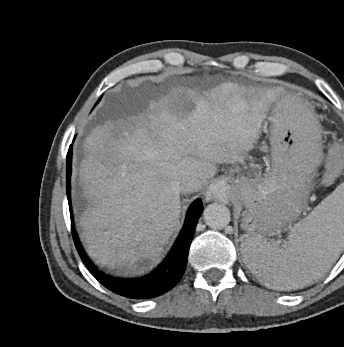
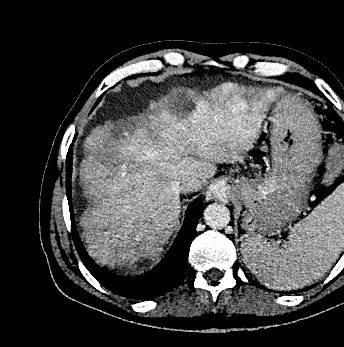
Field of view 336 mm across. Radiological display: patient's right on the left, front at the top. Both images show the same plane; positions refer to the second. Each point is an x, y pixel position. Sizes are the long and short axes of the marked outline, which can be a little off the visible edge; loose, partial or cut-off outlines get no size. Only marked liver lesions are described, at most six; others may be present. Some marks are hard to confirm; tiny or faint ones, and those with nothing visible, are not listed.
Abdominal CT, portal venous phase, axial image, shown in an abdominal window and a narrow liver window.
Two marked liver lesions are seen on this slice. (1) Round poorly enhancing, hypoattenuating lesion, 31 x 29 mm, in the left hepatic lobe, at (179, 103). (2) Hypoattenuating focal lesion in the right lobe, at (117, 134). Lesion 1 measures about 45 HU against about 85 HU in the liver around it.